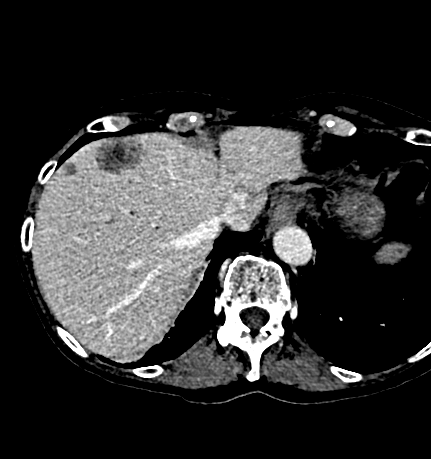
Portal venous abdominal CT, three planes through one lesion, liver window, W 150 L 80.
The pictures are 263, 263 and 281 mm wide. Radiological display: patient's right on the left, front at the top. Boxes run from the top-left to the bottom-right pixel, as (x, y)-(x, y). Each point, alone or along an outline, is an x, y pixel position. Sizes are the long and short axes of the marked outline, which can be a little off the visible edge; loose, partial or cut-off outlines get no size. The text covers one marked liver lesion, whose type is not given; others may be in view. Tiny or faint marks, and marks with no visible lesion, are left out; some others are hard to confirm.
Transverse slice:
An ovoid hypoattenuating, poorly enhancing mass lesion is seen in the right hepatic lobe; it measures about 3.0 x 2.0 cm on this slice. It measures about 55 HU against about 105 HU in the liver around it. Its outline runs through (124, 140) (132, 140) (141, 145) (143, 154) (139, 162) (134, 166) (119, 172) (102, 169) (96, 160) (96, 151) (98, 147) (106, 142).
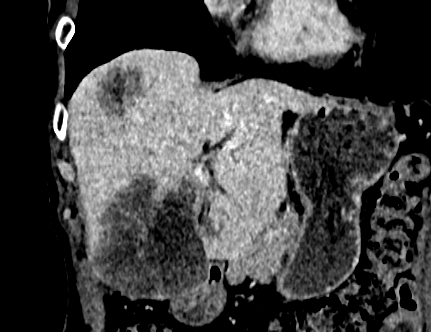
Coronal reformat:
3.4 x 2.5 cm. Its outline runs through (116, 67) (119, 67) (120, 69) (125, 69) (126, 67) (138, 67) (141, 70) (143, 80) (143, 92) (141, 96) (134, 101) (124, 114) (121, 115) (110, 114) (102, 109) (96, 97) (97, 83) (110, 70) (115, 69).
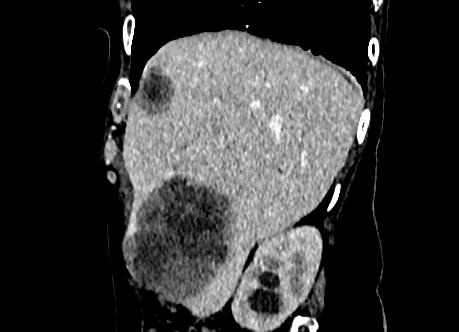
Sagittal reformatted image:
3.0 x 2.0 cm. Its outline runs through (152, 67) (160, 70) (168, 77) (171, 83) (172, 92) (168, 107) (164, 112) (147, 115) (140, 109) (138, 100) (143, 80) (149, 69).
Impression: The lesion has a longest axial diameter of 30 mm over all slices, spans 30 mm from top to bottom and holds about 9.2 mL.